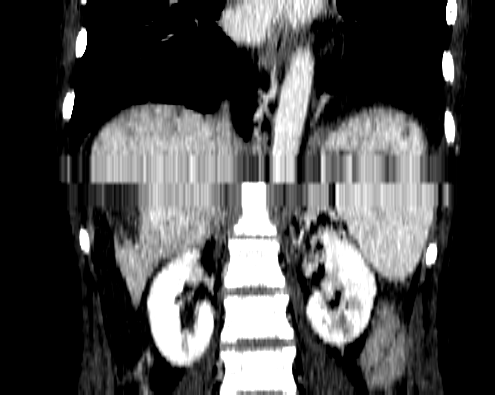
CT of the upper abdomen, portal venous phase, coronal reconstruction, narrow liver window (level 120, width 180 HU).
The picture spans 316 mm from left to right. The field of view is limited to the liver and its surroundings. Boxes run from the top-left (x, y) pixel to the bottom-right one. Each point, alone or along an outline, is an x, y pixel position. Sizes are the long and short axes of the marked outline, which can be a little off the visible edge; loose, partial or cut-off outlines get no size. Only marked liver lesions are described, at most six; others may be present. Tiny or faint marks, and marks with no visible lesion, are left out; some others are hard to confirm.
At least three marked liver lesions are seen on this plane. (1) 41 x 28 mm ovoid hypoattenuating, poorly enhancing lesion in the right lobe, within (102, 183) to (142, 243). (2) Hypoattenuating lesion in the left liver lobe, at (407, 129). (3) Hypoattenuating lesion, in the right lobe, at (151, 114). Lesion 1 is hypoattenuating to the liver parenchyma by about 95 HU (60 versus 155 HU).